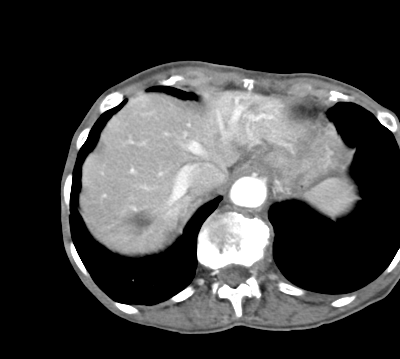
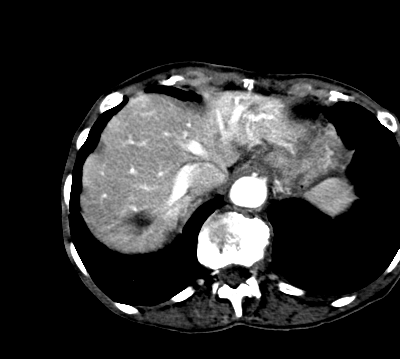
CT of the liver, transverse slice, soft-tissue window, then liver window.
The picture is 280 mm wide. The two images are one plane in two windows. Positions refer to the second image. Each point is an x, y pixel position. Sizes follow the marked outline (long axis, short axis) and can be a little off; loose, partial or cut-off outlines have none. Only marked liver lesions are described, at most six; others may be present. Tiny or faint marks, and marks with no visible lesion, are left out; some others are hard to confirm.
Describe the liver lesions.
This slice shows two marked liver lesions. (1) 19 by 16 mm hypoattenuating lesion in the right lobe, posteriorly, at (139, 222). (2) Hypoattenuating focal lesion in the left lobe, at (255, 108). This slice passes near its upper end.
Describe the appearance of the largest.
Lesion 1 is hypoattenuating to the liver parenchyma by about 65 HU (50 versus 115 HU).